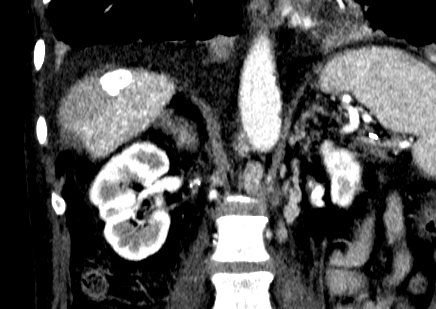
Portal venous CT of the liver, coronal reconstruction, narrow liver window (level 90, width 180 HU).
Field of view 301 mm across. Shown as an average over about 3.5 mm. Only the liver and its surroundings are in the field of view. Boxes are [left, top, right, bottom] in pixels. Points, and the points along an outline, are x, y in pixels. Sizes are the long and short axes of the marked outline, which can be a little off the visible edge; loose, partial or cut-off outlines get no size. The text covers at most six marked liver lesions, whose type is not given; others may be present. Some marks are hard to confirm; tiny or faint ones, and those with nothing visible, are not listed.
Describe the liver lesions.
A hyperattenuating lesion is seen in the right liver lobe.
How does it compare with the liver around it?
It contains markedly hyperattenuating material (over 500 HU) at (109, 80).
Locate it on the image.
It lies at (111, 81).